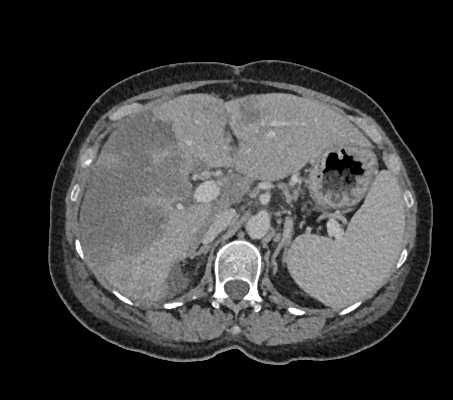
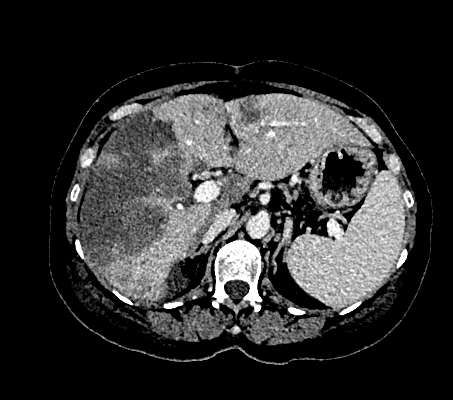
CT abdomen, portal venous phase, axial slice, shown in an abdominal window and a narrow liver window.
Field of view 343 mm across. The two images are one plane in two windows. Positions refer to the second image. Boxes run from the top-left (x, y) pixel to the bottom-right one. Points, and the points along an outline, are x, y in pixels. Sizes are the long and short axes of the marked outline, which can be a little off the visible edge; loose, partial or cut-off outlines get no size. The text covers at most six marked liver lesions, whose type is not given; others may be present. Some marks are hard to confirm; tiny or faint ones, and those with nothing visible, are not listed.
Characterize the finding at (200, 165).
Hypoattenuating lesion in the liver.
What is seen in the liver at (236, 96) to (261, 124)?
Hypoattenuating, poorly enhancing focal lesion in the left liver lobe, abutting the liver capsule, about 24 x 20 mm. It measures about 50 HU against about 80 HU in the liver around it.
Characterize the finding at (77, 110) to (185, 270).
Hypoattenuating, poorly enhancing lesion mostly in the right hepatic lobe, about 127 x 66 mm. It is hypoattenuating to the liver parenchyma by about 40 HU (35 versus 75 HU).